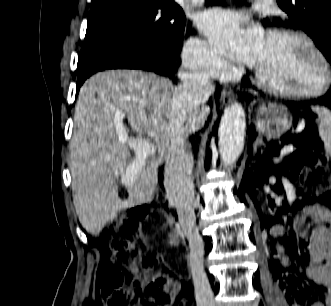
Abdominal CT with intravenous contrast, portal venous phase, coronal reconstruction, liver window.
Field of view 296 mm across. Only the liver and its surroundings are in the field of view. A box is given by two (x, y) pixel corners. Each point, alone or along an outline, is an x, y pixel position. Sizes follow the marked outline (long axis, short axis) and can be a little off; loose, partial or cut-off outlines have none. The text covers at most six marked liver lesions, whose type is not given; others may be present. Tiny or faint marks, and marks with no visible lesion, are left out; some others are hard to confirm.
FINDINGS: Two marked liver lesions are seen on this plane. (1) 13 by 9 mm ovoid hypoattenuating lesion in the right hepatic lobe, outline (120, 186) (124, 186) (126, 188) (128, 195) (127, 198) (120, 198) (118, 194) (118, 190). (2) Hypoattenuating lesion, 4 mm, in the right hepatic lobe, within (95, 94)-(98, 97). At this size, lesion 2 is too small to characterize. Lesion 1 is hypoattenuating to the liver parenchyma by about 80 HU (20 versus 100 HU). Its margin is well defined.
Conclusion: Multiple liver lesions in the right lobe, up to 1.3 cm here.